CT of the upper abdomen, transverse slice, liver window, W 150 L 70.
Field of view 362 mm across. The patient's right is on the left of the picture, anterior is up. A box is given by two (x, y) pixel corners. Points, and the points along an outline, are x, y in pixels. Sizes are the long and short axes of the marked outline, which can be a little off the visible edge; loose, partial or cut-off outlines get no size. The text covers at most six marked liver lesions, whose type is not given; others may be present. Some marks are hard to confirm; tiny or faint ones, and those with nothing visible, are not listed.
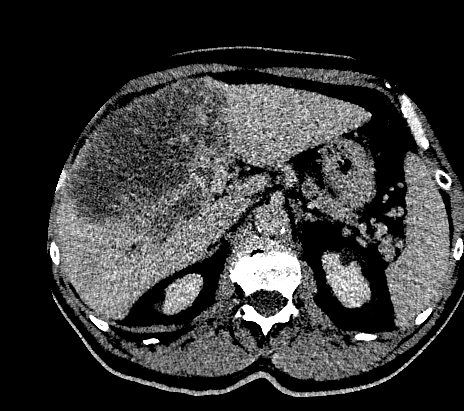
On this image: A hypoattenuating lesion is seen mostly in the right hepatic lobe; it measures about 149 x 103 mm on this slice. It is hypoattenuating to the liver parenchyma by about 35 HU (40 versus 75 HU). Location on the image: (66, 80)-(234, 242).
Impression: Hypoattenuating lesion mostly in the right hepatic lobe, up to 14.9 cm here.